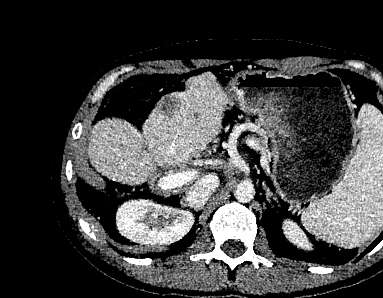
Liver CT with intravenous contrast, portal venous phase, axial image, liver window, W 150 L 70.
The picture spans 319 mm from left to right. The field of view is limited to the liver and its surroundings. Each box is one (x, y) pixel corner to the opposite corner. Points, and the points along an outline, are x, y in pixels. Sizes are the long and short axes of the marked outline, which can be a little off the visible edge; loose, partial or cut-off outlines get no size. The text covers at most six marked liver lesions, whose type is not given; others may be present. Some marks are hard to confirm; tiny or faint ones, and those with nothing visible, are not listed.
Description: Two focal liver lesions are marked on this slice. (1) Rounded hypoattenuating focal lesion, 20 x 17 mm, in the liver, abutting the liver capsule, outline 166,96 174,96 179,101 178,110 175,115 171,118 166,117 159,109 160,101. (2) Hypoattenuating focal lesion, 7 mm, in the liver, within (192, 111) to (199, 117). Lesion 1 measures about 60 HU against about 100 HU in the liver around it.
Conclusion: Multiple liver lesions, up to 2.0 cm here.